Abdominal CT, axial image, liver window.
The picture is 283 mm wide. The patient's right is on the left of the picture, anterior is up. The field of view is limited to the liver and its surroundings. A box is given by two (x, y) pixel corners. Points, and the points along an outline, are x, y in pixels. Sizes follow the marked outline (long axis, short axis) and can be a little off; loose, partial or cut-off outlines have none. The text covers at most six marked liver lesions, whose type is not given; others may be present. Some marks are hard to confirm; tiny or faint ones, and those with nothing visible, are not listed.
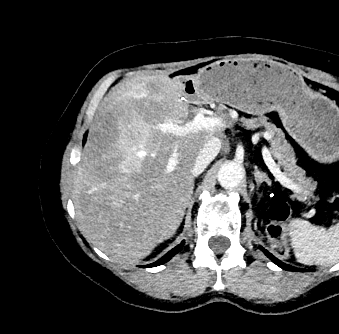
On this image: This slice shows two marked areas that join into one lesion outside it. (1a) Mildly hypoattenuating part in the right lobe, at (101, 139). (1b) Part, mostly in the right hepatic lobe, at (132, 134). Part 1a is hypoattenuating to the liver parenchyma by about 15 HU (55 versus 70 HU). Its outline is notched, as when neighboring lesions touch.